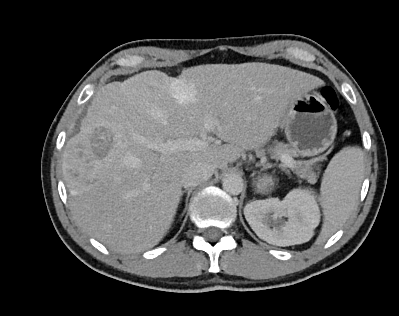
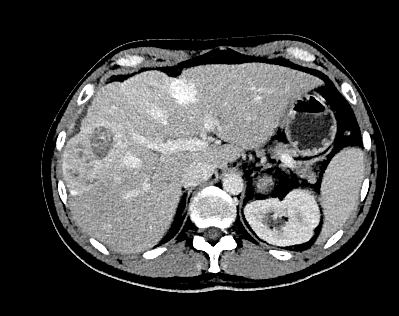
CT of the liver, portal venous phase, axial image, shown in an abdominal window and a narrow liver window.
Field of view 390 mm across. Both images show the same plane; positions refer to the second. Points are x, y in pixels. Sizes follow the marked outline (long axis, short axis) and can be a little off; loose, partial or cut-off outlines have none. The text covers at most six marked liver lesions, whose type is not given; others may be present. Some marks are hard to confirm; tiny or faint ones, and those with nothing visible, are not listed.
Description: This slice shows two marked liver lesions. (1) Large ovoid mass lesion with heterogeneous enhancement, in the right lobe, at (87, 154). This slice passes near its lower end. (2) Oval hyperattenuating lesion, mostly in the left hepatic lobe, at (179, 89). It is larger on the slices above.
Impression: Multiple liver lesions in both lobes.